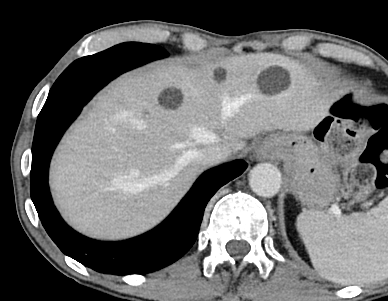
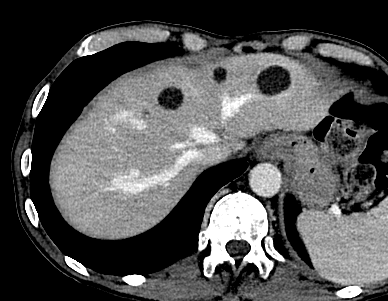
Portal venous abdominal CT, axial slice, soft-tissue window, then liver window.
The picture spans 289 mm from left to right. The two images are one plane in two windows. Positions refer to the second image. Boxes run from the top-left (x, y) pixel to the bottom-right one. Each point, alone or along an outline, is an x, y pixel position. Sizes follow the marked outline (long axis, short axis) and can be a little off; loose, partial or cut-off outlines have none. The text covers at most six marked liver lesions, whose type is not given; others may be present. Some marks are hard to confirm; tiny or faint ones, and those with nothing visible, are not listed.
{"findings": "This slice shows three marked liver lesions. (1) 25 x 20 mm hypoattenuating lesion in the left liver lobe, outline 270,67 280,67 284,69 288,74 289,82 287,87 274,94 263,93 259,89 257,83 259,75 264,70. (2) Rounded hypoattenuating lesion, 18 x 17 mm, in the liver, outline 167,88 178,89 181,93 181,102 176,108 165,108 161,105 159,101 160,94. (3) 11 x 9 mm hypoattenuating lesion in the left hepatic lobe, outline 217,68 222,68 225,70 225,78 220,82 216,81 214,78 214,71.", "appearance": "Lesion 1's attenuation is about 10 HU; the adjacent liver is about 115 HU. It is well defined.", "impression": "Multiple liver lesions, up to 2.5 cm here. All are hypoattenuating to the liver."}